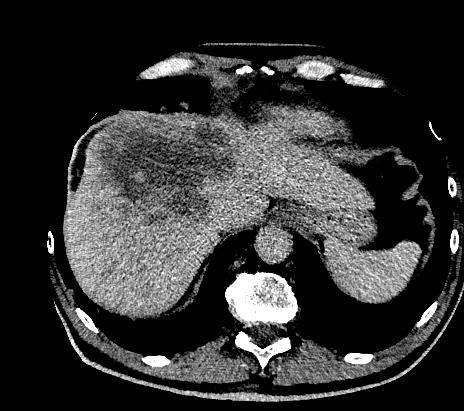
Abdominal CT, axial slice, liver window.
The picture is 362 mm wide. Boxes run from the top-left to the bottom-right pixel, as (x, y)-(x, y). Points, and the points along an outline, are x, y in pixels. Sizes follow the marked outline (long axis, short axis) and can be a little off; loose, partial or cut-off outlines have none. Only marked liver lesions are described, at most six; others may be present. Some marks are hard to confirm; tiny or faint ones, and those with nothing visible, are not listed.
FINDINGS: A large hypoattenuating mass lesion is seen mostly in the right hepatic lobe. Its attenuation is about 45 HU; the adjacent liver is about 80 HU. Location on the image: (147, 165).
Summary: Large hypoattenuating mass lesion mostly in the right hepatic lobe on this slice.